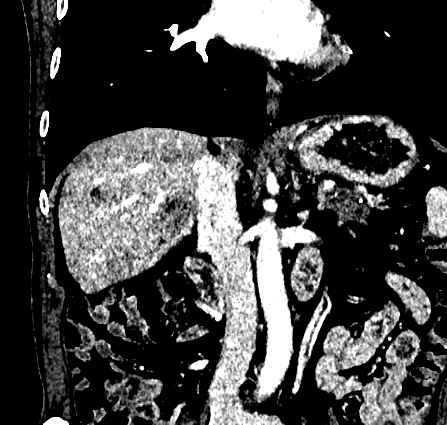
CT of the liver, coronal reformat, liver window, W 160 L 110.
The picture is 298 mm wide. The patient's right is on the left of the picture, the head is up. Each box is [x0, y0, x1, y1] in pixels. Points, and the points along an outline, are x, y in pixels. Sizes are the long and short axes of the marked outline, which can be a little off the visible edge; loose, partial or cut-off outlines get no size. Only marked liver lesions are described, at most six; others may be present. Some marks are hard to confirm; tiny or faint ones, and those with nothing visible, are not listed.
At least two marked liver lesions are seen on this plane. (1) Round hypoattenuating focal lesion, 2.7 x 2.3 cm, in the right hepatic lobe, outline 172,197 179,197 187,201 190,206 191,214 187,226 180,232 163,233 158,229 156,215 161,204 167,198. (2) Hypoattenuating focal lesion, in the right liver lobe, at (95, 192). Lesion 1 is hypoattenuating to the liver parenchyma by about 45 HU (90 versus 135 HU). Its attenuation is heterogeneous, from about 30 to 130 HU.